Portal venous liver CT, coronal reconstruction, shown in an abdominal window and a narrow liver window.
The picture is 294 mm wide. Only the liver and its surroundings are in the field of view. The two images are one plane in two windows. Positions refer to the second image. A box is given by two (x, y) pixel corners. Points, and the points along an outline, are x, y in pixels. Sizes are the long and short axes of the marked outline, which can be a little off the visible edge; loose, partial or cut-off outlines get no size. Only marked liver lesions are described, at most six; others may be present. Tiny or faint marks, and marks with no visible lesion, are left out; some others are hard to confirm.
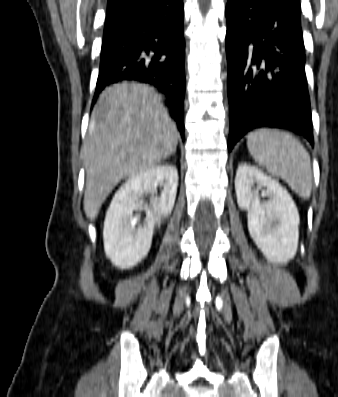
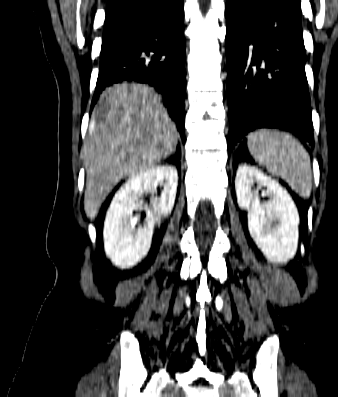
Findings: This plane shows two marked liver lesions. (1) Hypoattenuating focal lesion, 21 by 12 mm, in the right lobe, subcapsular, outline (102, 100) (104, 100) (105, 104) (108, 104) (108, 113) (106, 120) (104, 120) (103, 123) (96, 123) (96, 121) (94, 120) (95, 110) (97, 104) (101, 104). (2) Hypoattenuating lesion, in the right lobe, at (120, 111). Lesion 1 is hypoattenuating to the liver parenchyma by about 30 HU (55 versus 85 HU).
Impression: Two liver lesions in the right lobe on this plane.